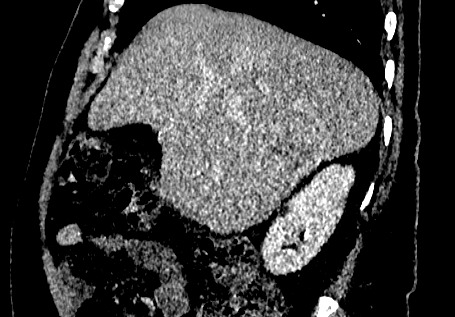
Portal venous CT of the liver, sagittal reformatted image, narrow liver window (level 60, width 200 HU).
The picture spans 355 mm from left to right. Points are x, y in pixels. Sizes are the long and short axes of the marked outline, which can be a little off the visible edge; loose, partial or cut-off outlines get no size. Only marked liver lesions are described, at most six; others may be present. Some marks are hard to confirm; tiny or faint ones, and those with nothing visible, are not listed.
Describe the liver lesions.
There is a slightly hypoattenuating lesion in the right lobe.
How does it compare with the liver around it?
It measures about 60 HU against about 75 HU in the liver around it. It enhances only in part, measuring from about 15 to 90 HU.
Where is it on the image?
Position: (293, 152).